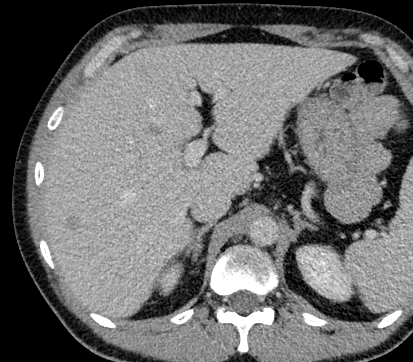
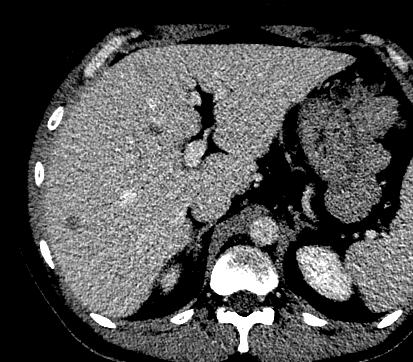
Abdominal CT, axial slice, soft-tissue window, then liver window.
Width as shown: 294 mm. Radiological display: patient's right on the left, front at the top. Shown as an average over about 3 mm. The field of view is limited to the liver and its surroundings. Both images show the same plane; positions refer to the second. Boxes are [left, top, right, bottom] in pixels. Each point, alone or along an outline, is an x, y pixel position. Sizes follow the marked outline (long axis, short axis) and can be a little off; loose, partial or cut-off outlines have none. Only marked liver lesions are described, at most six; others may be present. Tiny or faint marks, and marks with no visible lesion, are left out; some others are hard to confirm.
On this image: This slice shows two marked liver lesions. (1) Rounded hypoattenuating lesion, 1.1 x 1.1 cm, in the right lobe, within [65, 216, 80, 230]. (2) 0.6 x 0.4 cm hypoattenuating lesion in the liver, within [152, 128, 159, 133]. At this size, lesion 2 is too small to characterize. Lesion 1 measures about 75 HU against about 100 HU in the liver around it.
Impression: Multiple liver lesions, up to 1.1 cm here.